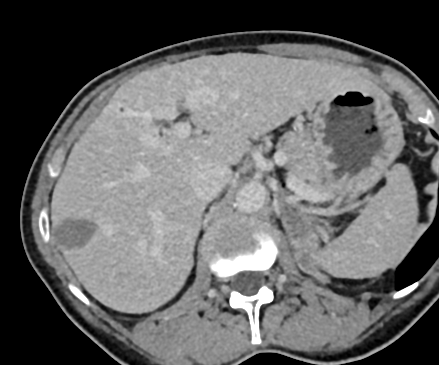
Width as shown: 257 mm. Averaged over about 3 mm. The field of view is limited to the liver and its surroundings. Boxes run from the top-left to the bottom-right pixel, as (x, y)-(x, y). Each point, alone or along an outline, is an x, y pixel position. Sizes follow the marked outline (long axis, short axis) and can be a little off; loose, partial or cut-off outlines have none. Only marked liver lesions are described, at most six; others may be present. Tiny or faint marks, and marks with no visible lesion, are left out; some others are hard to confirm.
CT of the liver, axial image, soft-tissue window.
An oval hypoattenuating lesion is seen in the right lobe; it measures about 24 x 18 mm on this slice. It measures about 50 HU against about 110 HU in the liver around it. Its margin is well defined. Location on the image: (56, 218)-(95, 248).